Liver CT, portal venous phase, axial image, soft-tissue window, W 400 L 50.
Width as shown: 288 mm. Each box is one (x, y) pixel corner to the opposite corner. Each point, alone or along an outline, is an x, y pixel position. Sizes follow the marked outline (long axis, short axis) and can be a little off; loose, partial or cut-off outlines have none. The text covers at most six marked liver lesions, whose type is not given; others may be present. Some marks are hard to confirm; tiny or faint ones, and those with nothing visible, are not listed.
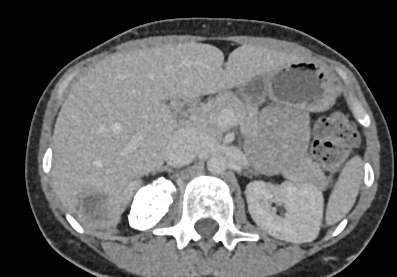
Findings: There is a hypoattenuating lesion in the right liver lobe, toward the back. Its attenuation is about 60 HU; the adjacent liver is about 95 HU. It is partially enhancing, ranging from about 25 to 90 HU. It lies at (92, 203).
Impression: Hypoattenuating lesion in the right liver lobe.